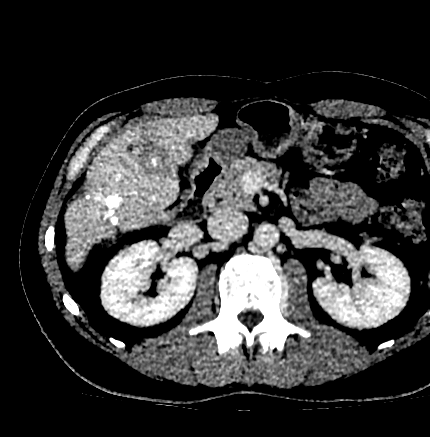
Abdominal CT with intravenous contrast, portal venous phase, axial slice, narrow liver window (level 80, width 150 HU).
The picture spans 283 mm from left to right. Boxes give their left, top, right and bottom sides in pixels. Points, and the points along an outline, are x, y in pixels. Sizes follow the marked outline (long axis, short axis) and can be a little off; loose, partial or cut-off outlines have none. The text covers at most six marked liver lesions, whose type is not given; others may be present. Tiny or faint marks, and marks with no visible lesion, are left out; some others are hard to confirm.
Three focal liver lesions are marked on this slice. (1) Hypoattenuating focal lesion, 27 x 21 mm, in the liver, within left=136, top=139, right=173, bottom=174. (2) Markedly hyperattenuating lesion in the right liver lobe, at (115, 203). (3) 4 mm hypoattenuating lesion in the right liver lobe, within left=128, top=146, right=132, bottom=150. Lesion 3 is too small to characterize. Lesion 1 is hypoattenuating to the liver parenchyma by about 25 HU (80 versus 105 HU). It enhances unevenly, from about 60 to 115 HU.